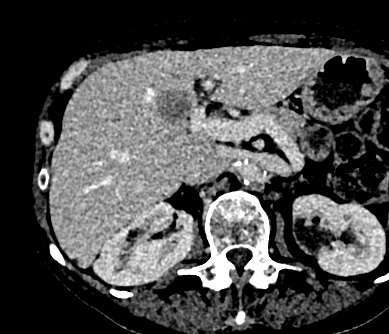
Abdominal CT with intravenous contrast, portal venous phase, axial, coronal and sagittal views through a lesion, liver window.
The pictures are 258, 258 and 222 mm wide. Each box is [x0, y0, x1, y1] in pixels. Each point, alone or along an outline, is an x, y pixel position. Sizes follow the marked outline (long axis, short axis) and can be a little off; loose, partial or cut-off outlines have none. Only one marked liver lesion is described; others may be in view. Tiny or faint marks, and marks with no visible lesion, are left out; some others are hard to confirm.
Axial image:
There is a hypoattenuating focal lesion in the liver, measuring about 25 by 24 mm. It measures about 65 HU against about 95 HU in the liver around it. Position: [156, 90, 190, 124].
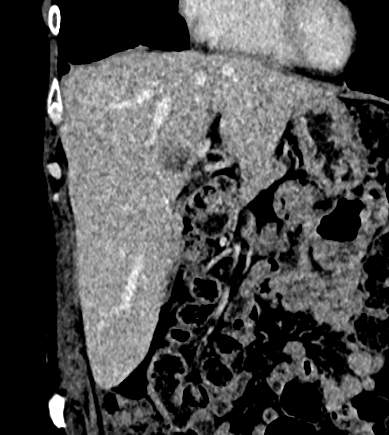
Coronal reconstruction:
23 by 20 mm. Location on the image: [156, 143, 190, 172].
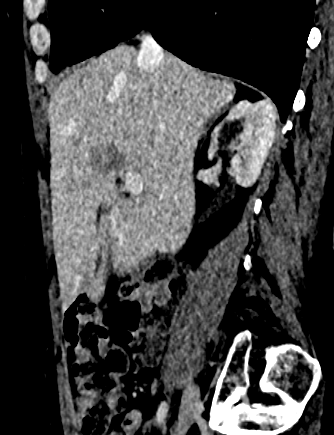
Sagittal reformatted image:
24 by 21 mm. Its bounding box is [90, 143, 124, 172].
Summary: The lesion has a longest axial diameter of 25 mm over all slices, spans 20 mm from top to bottom and holds about 5.8 mL.